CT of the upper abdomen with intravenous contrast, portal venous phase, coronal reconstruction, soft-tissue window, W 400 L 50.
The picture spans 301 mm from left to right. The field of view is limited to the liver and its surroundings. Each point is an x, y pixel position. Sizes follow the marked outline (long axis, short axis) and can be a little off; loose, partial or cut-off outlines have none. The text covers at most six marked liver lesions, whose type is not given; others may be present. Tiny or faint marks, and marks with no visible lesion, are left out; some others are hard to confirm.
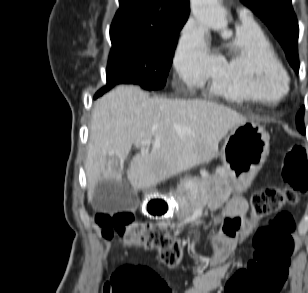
There are three marked areas on this plane; they are parts of two liver lesions. (1) 2.0 x 2.0 cm round hypoattenuating focal lesion in the right lobe, at (111, 164). (2a) Hypoattenuating part, 1.9 x 1.6 cm, in the liver, at (159, 167). (2b) 1.5 x 1.4 cm round hypoattenuating part in the liver, at (201, 150). Lesion 1 is hypoattenuating to the liver parenchyma by about 30 HU (80 versus 110 HU).